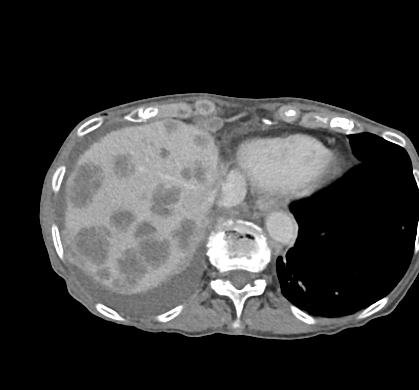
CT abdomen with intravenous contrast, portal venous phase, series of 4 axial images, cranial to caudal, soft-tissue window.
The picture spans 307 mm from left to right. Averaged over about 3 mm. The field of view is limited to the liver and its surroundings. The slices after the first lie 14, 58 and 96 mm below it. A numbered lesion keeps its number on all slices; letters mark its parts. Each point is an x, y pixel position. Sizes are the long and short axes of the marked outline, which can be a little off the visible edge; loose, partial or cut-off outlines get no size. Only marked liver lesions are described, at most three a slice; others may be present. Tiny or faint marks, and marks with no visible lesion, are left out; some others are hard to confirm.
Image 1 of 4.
There are eight marked areas on this slice; they are parts of four liver lesions. (1a) Large hypoattenuating, poorly enhancing part, in the right lobe, at (90, 246). (1b) Hypoattenuating, poorly enhancing part, 36 by 24 mm, in the right lobe, at (85, 183). (1c) 26 by 21 mm poorly enhancing, hypoattenuating part in the right lobe, at (164, 199). Part 1a is hypoattenuating to the liver parenchyma by about 55 HU (45 versus 100 HU). It could be a cluster of lesions or two adjacent lesions that have merged.
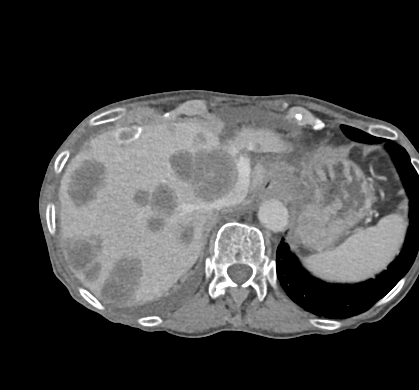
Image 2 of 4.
There are six marked areas on this slice; they are parts of three liver lesions. (1a) Hypoattenuating, poorly enhancing part, 66 by 40 mm overall, in the right hepatic lobe, at (119, 285). (2) Hypoattenuating, poorly enhancing mass, 51 by 40 mm, in the liver, at (211, 173). (1b) Oval hypoattenuating, poorly enhancing part, 37 by 25 mm, in the right liver lobe, at (85, 182). Part 1a's attenuation is about 45 HU; the adjacent liver is about 100 HU. It could be a cluster of lesions or two adjacent lesions that have merged.
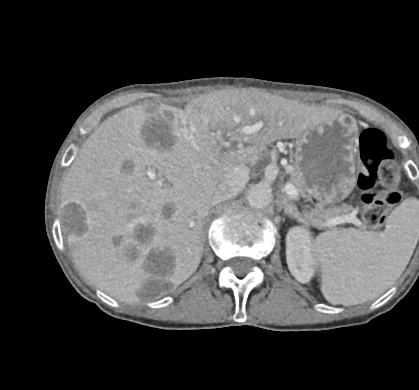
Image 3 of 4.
There are eight marked areas on this slice; they are parts of four liver lesions. (1a) Lobulated hypoattenuating part in the right liver lobe, posteriorly, 45 by 25 mm overall, at (159, 263). (3) 37 by 26 mm poorly enhancing, hypoattenuating lesion in the liver, at (157, 133). (1b) Lobulated hypoattenuating, poorly enhancing part in the right liver lobe, 31 by 16 mm overall, at (143, 234). Part 1a is hypoattenuating to the liver parenchyma by about 60 HU (40 versus 100 HU). It could be a cluster of lesions or two adjacent lesions that have merged.
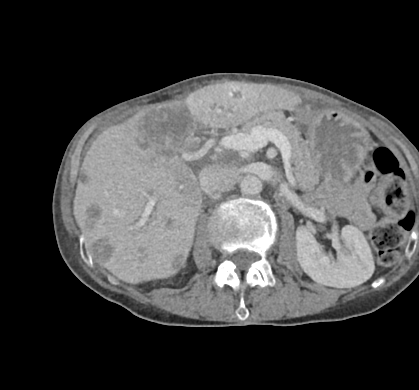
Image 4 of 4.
This slice shows at least seven marked areas, which belong to at least six liver lesions. (4) 46 by 36 mm hypoattenuating, poorly enhancing mass lesion in the liver, at (163, 129). (5a) Round hypoattenuating, poorly enhancing part, 19 by 18 mm, in the right lobe, posteriorly, at (101, 249). (5b) 20 by 12 mm oval hypoattenuating, poorly enhancing part in the right hepatic lobe, at (93, 213). Lesion 4 is hypoattenuating to the liver parenchyma by about 40 HU (50 versus 90 HU).
IMPRESSION: The scan holds more than 15 marked liver lesions in both lobes.